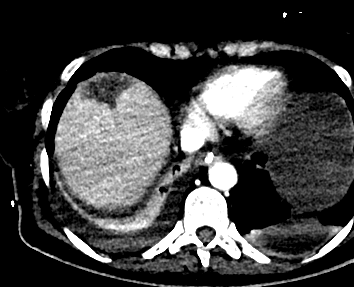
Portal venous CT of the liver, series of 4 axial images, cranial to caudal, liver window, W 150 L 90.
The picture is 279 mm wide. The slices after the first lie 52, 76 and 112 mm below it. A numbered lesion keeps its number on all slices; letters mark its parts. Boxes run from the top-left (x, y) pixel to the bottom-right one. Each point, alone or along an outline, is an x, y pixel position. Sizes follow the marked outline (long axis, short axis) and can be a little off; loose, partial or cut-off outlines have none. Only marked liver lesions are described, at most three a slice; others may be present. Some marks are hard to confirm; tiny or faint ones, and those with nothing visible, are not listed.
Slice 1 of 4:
(1) Ovoid hypoattenuating, poorly enhancing lesion mostly in the right hepatic lobe, about 37 x 26 mm. It is hypoattenuating to the liver parenchyma by about 75 HU (50 versus 125 HU). Location on the image: (83, 76) to (128, 108).
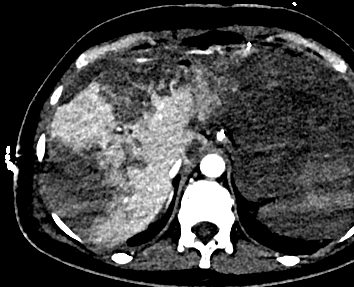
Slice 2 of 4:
This slice shows three marked areas, which belong to two liver lesions. (2a) 73 x 48 mm hypoattenuating part in the right liver lobe, within (48, 143) to (113, 231). (2b) Hypoattenuating part in the liver, at (124, 91). (3) Hypoattenuating focal lesion, in the right lobe, at (128, 148). Part 2a measures about 55 HU against about 110 HU in the liver around it. A markedly hyperattenuating focus of over 500 HU lies within it at (64, 225).
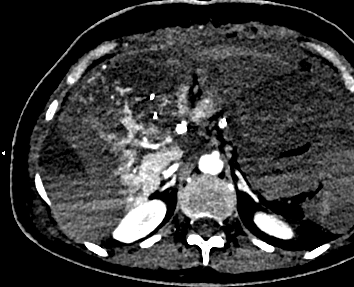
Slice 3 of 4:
(2) Large lobulated hypoattenuating mass mostly in the right hepatic lobe. It is hypoattenuating to the liver parenchyma by about 65 HU (55 versus 120 HU). It is heterogeneous, ranging from about 25 to 85 HU. It lies at (84, 177).
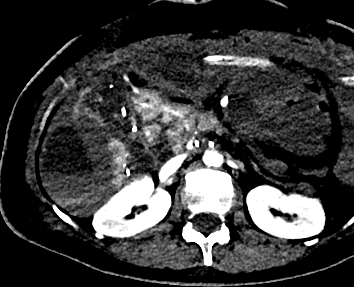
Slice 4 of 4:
(2) This slice shows a large mass lesion in the right lobe, subcapsular. It enhances only in part, measuring from about 20 to 90 HU. Location on the image: (80, 164).
Conclusion: Three marked liver lesions are seen on these slices in the right lobe.